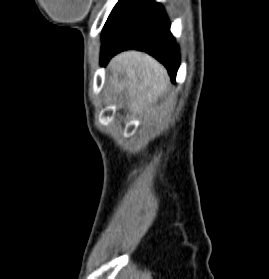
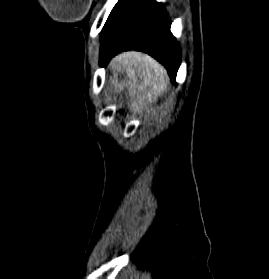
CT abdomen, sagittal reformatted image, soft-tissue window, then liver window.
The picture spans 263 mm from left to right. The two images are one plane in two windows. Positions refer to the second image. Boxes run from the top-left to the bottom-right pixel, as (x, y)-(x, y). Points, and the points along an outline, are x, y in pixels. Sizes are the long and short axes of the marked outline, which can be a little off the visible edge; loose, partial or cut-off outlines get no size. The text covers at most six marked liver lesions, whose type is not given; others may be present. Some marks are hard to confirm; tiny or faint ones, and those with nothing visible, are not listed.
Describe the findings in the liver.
At least two marked liver lesions are seen on this plane. (1) Hypoattenuating lesion in the right hepatic lobe, at (125, 98). Only its margin lies in this plane. (2) Hypoattenuating lesion in the right lobe, at (122, 77).
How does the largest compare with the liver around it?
Lesion 1 measures about 45 HU against about 85 HU in the liver around it.